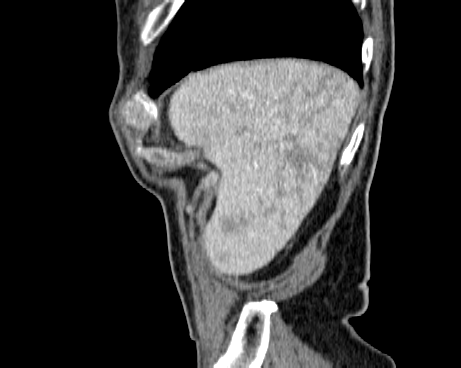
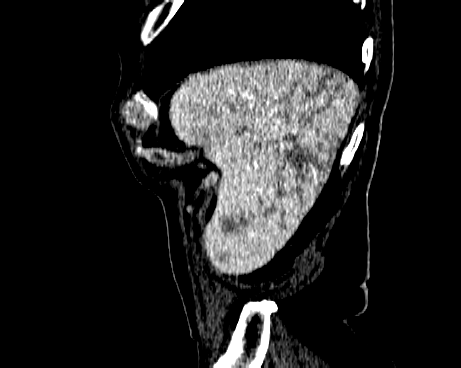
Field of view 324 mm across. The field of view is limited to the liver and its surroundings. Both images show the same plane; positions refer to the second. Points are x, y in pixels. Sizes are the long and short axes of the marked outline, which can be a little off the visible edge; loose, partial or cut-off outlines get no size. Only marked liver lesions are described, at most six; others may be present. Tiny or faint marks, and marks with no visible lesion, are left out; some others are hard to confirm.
CT of the upper abdomen with intravenous contrast, portal venous phase, sagittal reformat, soft-tissue window, then liver window.
This plane shows at least two marked liver lesions. (1) Hypoattenuating mass, in the right hepatic lobe, toward the back, at (304, 160). (2) 18 x 15 mm rounded hypoattenuating focal lesion in the right lobe, at (232, 224). Lesion 1 is hypoattenuating to the liver parenchyma by about 25 HU (100 versus 125 HU). It enhances unevenly, from about 65 to 135 HU. It may consist of adjoining lesions.